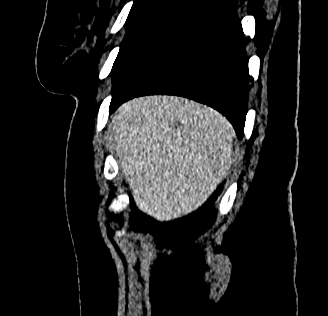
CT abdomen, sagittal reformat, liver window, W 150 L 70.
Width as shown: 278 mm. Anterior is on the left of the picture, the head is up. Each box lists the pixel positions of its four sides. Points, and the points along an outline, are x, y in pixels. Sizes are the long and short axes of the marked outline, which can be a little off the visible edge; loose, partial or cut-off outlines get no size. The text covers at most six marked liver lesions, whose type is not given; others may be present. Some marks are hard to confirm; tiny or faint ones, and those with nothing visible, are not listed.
Hypoattenuating focal lesion in the right liver lobe. Its attenuation is about 60 HU; the adjacent liver is about 85 HU. Position: (176, 123).